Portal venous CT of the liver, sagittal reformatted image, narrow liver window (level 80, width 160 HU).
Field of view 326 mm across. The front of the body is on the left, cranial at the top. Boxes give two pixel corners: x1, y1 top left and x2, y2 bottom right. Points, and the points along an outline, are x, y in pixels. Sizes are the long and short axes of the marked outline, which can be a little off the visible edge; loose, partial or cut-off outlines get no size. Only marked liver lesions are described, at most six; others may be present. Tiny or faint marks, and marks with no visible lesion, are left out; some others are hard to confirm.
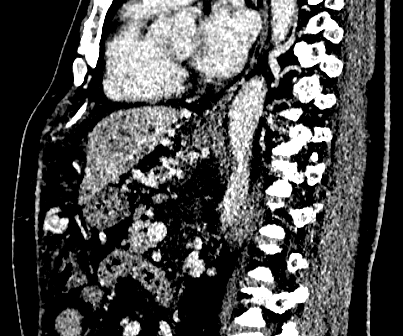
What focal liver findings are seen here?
One marked liver lesion appears as two separate parts on this plane. (1a) Mildly hypoattenuating part, 41 by 32 mm, in the left lobe, outline 121,113 131,114 136,117 138,121 140,131 135,135 134,144 128,151 125,152 105,152 99,150 93,144 91,140 91,135 96,129 96,127 103,121 108,119 112,115. (1b) 5 mm hypoattenuating part in the left lobe, outline 150,127 153,127 153,131 151,133 149,131.
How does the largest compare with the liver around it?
Part 1a is hypoattenuating to the liver parenchyma by about 15 HU (80 versus 95 HU).